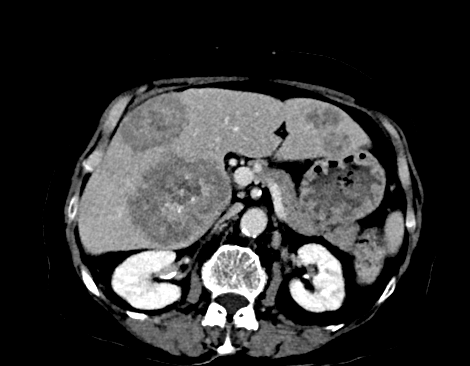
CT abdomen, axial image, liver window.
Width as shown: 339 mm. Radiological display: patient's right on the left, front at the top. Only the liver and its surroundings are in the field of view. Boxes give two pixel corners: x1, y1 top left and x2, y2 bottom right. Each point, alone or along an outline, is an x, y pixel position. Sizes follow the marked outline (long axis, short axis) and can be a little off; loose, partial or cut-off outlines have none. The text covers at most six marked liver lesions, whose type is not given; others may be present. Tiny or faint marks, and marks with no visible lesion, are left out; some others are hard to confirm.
There are four marked areas on this slice; they are parts of two liver lesions. (1a) 75 x 61 mm hypoattenuating part in the liver, outline 169,152 188,161 208,160 216,163 225,177 228,187 228,196 225,203 220,208 211,213 205,219 202,226 188,240 175,245 165,246 151,240 143,231 132,223 128,214 127,200 140,185 144,172. (1b) 52 x 34 mm ovoid hypoattenuating part in the liver, outline 171,95 176,96 186,108 186,122 181,132 167,145 157,146 144,151 133,150 124,142 119,133 121,125 125,119 150,100 161,96. (2a) 25 x 13 mm hypoattenuating part in the left lobe, outline 313,109 334,110 339,114 340,120 336,125 315,126 306,118 306,115. (2b) Hypoattenuating part, in the left lobe, at (334, 145). Part 1a measures about 75 HU against about 105 HU in the liver around it.